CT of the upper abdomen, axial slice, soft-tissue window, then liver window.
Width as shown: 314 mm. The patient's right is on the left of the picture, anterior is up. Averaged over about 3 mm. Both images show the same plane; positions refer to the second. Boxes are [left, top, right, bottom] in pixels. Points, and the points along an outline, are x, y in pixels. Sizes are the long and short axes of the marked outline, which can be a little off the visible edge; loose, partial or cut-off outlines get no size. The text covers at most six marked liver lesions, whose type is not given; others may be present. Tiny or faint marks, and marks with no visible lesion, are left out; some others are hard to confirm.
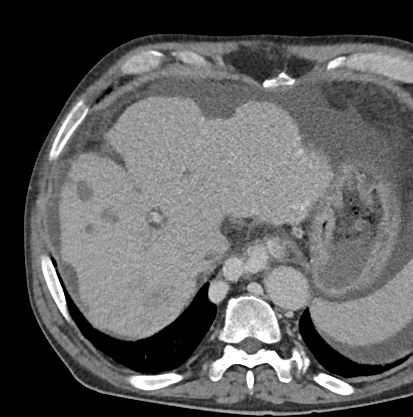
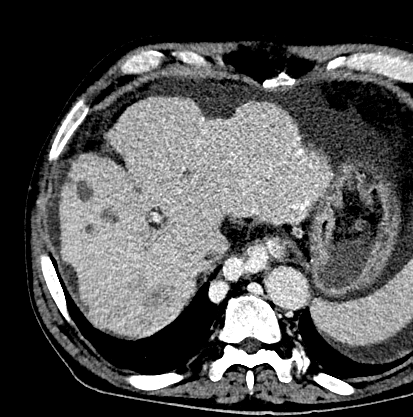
- Findings: Four focal liver lesions are marked on this slice. (1) Faintly hypoattenuating lesion in the right lobe, toward the back, at (160, 294). (2) Hypoattenuating lesion, 16 by 13 mm, in the right hepatic lobe, outline 79,181 84,181 91,187 93,193 90,198 82,200 78,197 76,192 76,185. (3) 15 by 11 mm oval hypoattenuating focal lesion in the right hepatic lobe, outline 105,208 111,208 117,215 118,220 112,223 103,220 100,216 100,213. (4) Hypoattenuating lesion, 7 mm, in the right hepatic lobe, outline 89,224 93,226 93,230 91,232 87,232 85,230 85,227. At this size, lesion 4 is too small to characterize.
- Appearance: Lesion 1's attenuation is about 75 HU; the adjacent liver is about 90 HU.
- Impression: Multiple liver lesions in the right lobe. All are hypoattenuating to the liver.